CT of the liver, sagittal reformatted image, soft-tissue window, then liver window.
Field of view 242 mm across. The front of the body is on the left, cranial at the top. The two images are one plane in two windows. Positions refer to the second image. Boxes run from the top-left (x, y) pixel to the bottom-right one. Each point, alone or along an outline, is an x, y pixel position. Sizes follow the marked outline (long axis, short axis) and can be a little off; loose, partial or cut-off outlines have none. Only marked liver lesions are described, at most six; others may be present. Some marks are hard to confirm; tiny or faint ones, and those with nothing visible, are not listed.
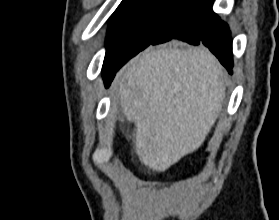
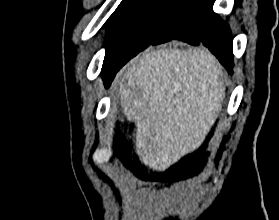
FINDINGS: This plane shows a slightly hypoattenuating lesion in the right liver lobe. Its attenuation is about 70 HU; the adjacent liver is about 85 HU. Location on the image: (134, 90).
Summary: Slightly hypoattenuating lesion in the right liver lobe on this plane.